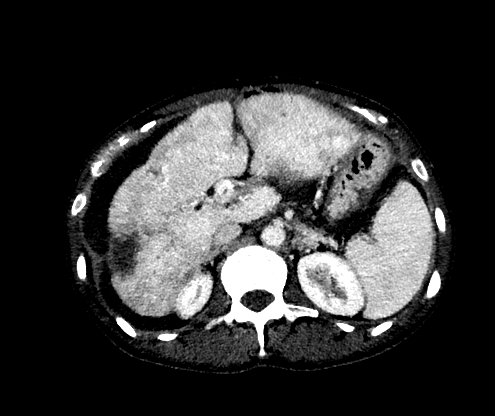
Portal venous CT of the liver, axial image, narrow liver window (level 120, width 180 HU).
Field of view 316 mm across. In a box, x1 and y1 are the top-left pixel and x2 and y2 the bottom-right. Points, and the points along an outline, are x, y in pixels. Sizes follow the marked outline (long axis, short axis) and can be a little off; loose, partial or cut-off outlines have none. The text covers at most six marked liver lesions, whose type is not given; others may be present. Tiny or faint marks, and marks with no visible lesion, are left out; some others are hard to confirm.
FINDINGS: At least two marked liver lesions are seen on this slice. (1) Hypoattenuating lesion in the right hepatic lobe, at (123, 252). (2) Hypoattenuating lesion in the liver, at (281, 169). This slice passes near its lower end. Lesion 1 is hypoattenuating to the liver parenchyma by about 90 HU (65 versus 155 HU). It shows heterogeneous contrast enhancement, from about 45 to 105 HU.
IMPRESSION: Multiple liver lesions.